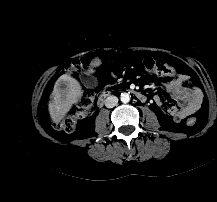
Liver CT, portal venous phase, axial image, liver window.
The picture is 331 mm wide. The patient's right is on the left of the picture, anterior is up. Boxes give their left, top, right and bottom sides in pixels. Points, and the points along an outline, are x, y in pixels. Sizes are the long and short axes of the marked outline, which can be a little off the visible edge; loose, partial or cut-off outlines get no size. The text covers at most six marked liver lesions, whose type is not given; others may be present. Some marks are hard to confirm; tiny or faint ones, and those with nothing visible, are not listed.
This slice shows a hypoattenuating lesion in the right hepatic lobe. It is larger on the slices above. It measures about 65 HU against about 90 HU in the liver around it. Location on the image: (63, 87).